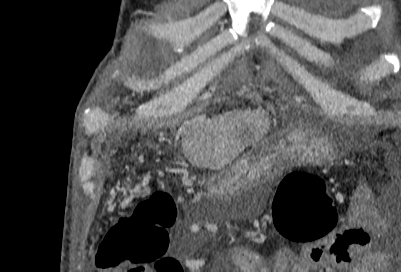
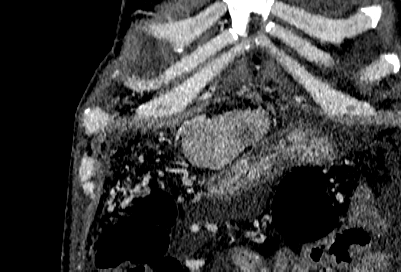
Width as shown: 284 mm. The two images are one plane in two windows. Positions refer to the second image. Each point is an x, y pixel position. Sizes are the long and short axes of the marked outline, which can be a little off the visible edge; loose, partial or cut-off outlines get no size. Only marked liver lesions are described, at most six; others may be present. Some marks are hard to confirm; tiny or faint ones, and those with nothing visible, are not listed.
Portal venous liver CT, coronal reformatted image, soft-tissue window, then liver window.
Round poorly enhancing, hypoattenuating lesion in the left hepatic lobe, about 15 x 14 mm. It measures about 45 HU against about 75 HU in the liver around it. It lies at (246, 132).